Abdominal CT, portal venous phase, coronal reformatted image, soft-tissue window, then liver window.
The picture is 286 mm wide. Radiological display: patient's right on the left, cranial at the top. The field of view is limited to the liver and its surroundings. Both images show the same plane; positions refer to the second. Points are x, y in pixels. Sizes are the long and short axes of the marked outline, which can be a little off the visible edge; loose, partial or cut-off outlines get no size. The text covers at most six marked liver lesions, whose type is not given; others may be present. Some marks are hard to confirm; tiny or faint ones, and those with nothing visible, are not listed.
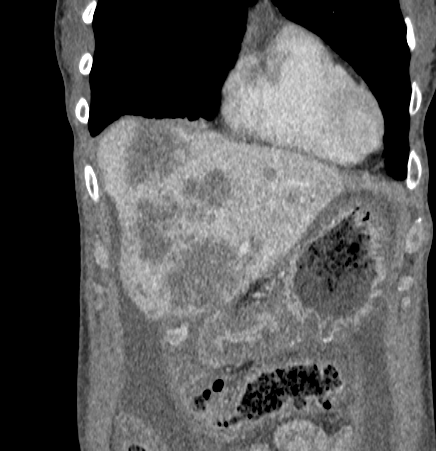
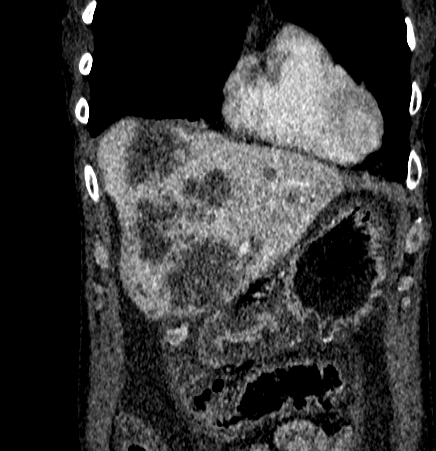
Two marked liver lesions are seen on this plane. (1) Large hypoattenuating lesion, in the liver, at (198, 273). (2) 9 mm hypoattenuating lesion in the left hepatic lobe, at (269, 173). Lesion 2 is too small to characterize. Lesion 1 measures about 60 HU against about 115 HU in the liver around it. It is partially enhancing, ranging from about 30 to 105 HU. It may consist of adjoining lesions.